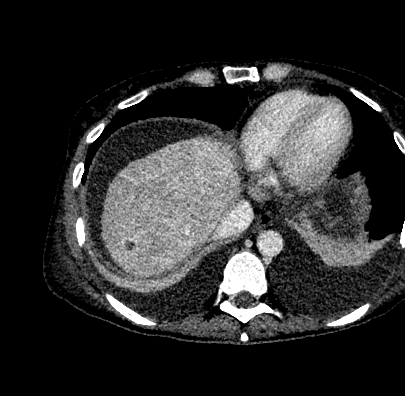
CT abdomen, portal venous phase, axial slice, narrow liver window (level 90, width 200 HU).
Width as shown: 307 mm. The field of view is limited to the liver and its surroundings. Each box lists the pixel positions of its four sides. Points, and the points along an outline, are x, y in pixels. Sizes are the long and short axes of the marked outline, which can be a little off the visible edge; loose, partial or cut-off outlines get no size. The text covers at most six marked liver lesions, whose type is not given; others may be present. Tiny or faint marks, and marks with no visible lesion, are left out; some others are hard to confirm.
Hypoattenuating lesion in the right liver lobe, about 7 mm. At this size it is too small to characterize. Position: left=126, top=241, right=134, bottom=249.